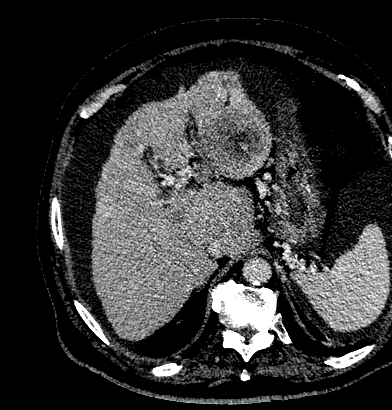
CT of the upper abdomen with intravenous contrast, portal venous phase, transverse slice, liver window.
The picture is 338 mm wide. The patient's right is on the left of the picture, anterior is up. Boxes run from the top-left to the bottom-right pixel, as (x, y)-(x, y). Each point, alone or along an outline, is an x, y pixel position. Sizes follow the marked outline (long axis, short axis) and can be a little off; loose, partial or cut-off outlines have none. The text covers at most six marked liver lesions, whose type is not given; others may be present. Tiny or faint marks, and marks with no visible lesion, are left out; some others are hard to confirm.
FINDINGS: This slice shows two marked liver lesions. (1) 53 x 50 mm rounded hypoattenuating mass in the left liver lobe, outline (223, 109) (235, 110) (248, 115) (262, 133) (261, 151) (244, 165) (220, 166) (216, 164) (206, 152) (204, 144) (204, 135) (206, 126) (216, 113). (2) 12 x 11 mm rounded hypoattenuating focal lesion in the liver, outline (175, 211) (181, 212) (184, 216) (183, 220) (179, 223) (174, 222) (171, 218) (172, 213). Lesion 1 is hypoattenuating to the liver parenchyma by about 20 HU (60 versus 80 HU).
IMPRESSION: Multiple liver lesions, up to 5.3 cm here.